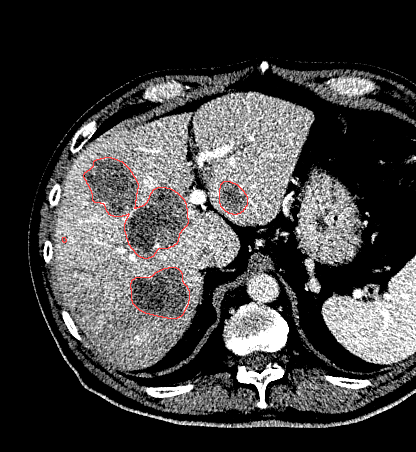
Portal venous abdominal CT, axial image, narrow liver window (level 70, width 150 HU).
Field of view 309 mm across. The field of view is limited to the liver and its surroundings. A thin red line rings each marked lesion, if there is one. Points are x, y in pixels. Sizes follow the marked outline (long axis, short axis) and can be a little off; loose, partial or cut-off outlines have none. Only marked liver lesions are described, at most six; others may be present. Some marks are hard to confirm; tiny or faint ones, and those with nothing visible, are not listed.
This slice shows four marked areas, which belong to three liver lesions. (1a) Lobulated hypoattenuating, poorly enhancing part, 8.5 x 5.2 cm overall, mostly in the right hepatic lobe, at (156, 225). (1b) Rounded hypoattenuating, poorly enhancing part, 4.4 x 3.9 cm, in the right hepatic lobe, toward the back, at (164, 294). (2) 2.5 x 1.9 cm hypoattenuating lesion in the left lobe, at (232, 198). (3) Hypoattenuating focal lesion, 0.3 cm, in the right hepatic lobe, at (64, 240). At this size, lesion 3 is too small to characterize. Part 1a is hypoattenuating to the liver parenchyma by about 50 HU (50 versus 100 HU). It may consist of adjoining lesions.